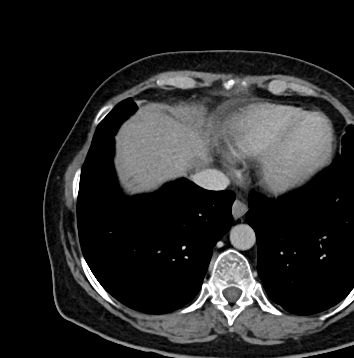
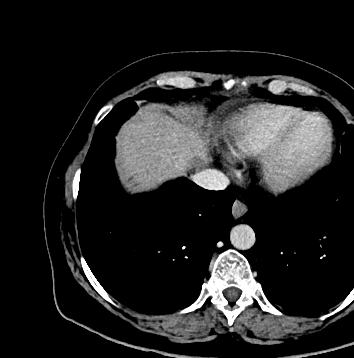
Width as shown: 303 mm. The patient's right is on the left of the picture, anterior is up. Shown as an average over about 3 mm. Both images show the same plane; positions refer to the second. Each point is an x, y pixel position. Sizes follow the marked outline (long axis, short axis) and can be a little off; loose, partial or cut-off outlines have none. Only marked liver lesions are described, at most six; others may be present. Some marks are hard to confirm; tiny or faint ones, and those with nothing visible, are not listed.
Abdominal CT with intravenous contrast, portal venous phase, transverse slice, shown in an abdominal window and a narrow liver window.
Poorly enhancing, hypoattenuating lesion in the liver, about 13 by 11 mm. It measures about 50 HU against about 80 HU in the liver around it. Location on the image: (195, 164).